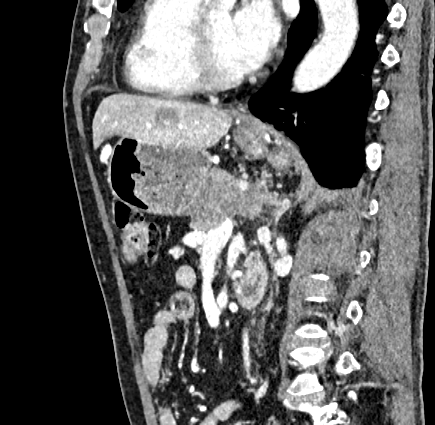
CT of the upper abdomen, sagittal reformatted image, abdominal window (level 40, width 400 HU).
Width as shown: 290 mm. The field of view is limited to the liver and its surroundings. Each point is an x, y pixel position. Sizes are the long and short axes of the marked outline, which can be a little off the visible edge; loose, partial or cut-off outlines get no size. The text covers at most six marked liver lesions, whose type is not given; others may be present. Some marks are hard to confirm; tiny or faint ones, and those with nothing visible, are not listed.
- Findings: A round hypoattenuating lesion is seen in the left lobe; it measures about 17 x 16 mm on this plane.
- Appearance: It is hypoattenuating to the liver parenchyma by about 60 HU (85 versus 145 HU).
- Impression: Round hypoattenuating lesion, 1.7 cm, in the left lobe.